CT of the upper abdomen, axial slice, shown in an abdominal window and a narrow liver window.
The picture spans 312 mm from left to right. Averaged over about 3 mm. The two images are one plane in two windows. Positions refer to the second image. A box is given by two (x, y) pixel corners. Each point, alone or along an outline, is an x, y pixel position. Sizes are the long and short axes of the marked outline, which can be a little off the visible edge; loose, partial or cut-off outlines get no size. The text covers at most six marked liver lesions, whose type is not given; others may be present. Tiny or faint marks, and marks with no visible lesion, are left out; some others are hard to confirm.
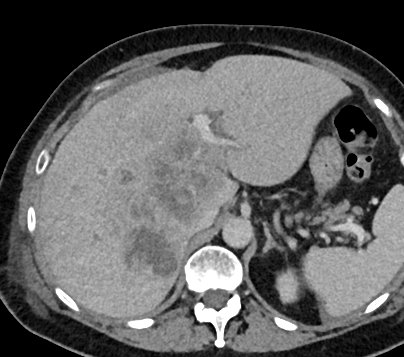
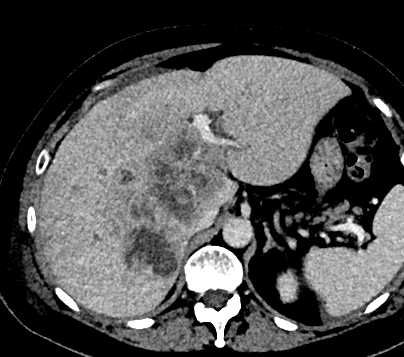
Large lobulated hypoattenuating lesion in the liver. It is hypoattenuating to the liver parenchyma by about 30 HU (60 versus 90 HU). Its attenuation is heterogeneous, from about 25 to 85 HU. Its outline is notched, as when neighboring lesions touch. Location on the image: (176, 179).